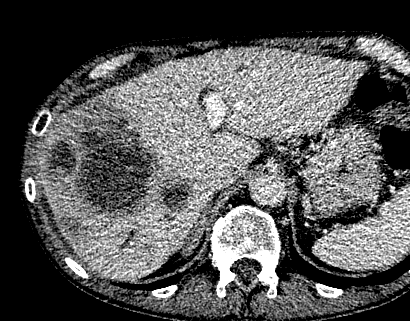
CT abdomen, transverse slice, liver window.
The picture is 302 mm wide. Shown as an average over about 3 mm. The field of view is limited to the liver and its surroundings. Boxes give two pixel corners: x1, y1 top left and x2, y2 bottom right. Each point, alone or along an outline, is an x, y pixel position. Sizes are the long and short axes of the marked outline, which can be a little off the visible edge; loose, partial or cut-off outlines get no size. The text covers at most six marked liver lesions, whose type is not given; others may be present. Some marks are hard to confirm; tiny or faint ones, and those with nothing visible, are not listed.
- Findings: One marked liver lesion appears as three separate parts on this slice. (1a) 8.8 x 7.3 cm hypoattenuating part in the right lobe, outline 93,98 105,101 122,113 127,127 155,161 146,194 129,212 101,212 81,198 74,174 52,178 47,171 49,153 57,142 62,140 74,146 78,144 82,119 87,114 88,102. (1b) Hypoattenuating part, 2.4 x 2.2 cm, in the right hepatic lobe, outline 179,179 187,181 190,188 189,195 183,206 180,208 170,208 162,201 160,190 166,180. (1c) Hypoattenuating part, in the right lobe, posteriorly, at (73, 227).
- Appearance: Part 1a's attenuation is about 40 HU; the adjacent liver is about 80 HU.